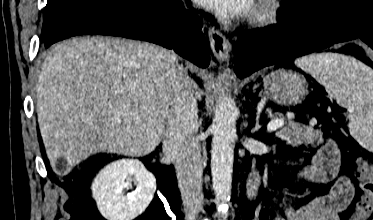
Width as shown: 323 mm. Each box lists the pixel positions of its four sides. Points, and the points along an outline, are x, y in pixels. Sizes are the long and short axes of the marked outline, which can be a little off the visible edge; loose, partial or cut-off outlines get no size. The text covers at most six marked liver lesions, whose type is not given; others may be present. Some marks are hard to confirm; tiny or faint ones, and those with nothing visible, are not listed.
Abdominal CT, coronal reformatted image, liver window, W 200 L 70.
Findings: There is a round hypoattenuating lesion in the right liver lobe, measuring about 14 x 13 mm. It is hypoattenuating to the liver parenchyma by about 70 HU (20 versus 90 HU). Position: left=54, top=157, right=68, bottom=172.
Summary: Round hypoattenuating lesion in the right liver lobe, up to 1.4 cm here.